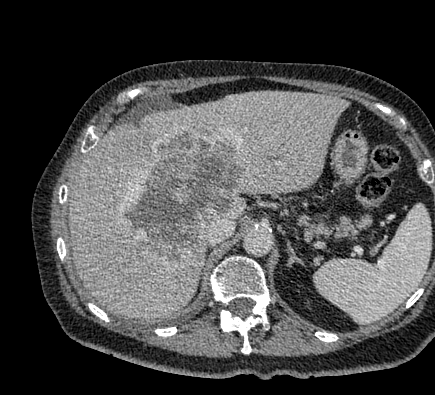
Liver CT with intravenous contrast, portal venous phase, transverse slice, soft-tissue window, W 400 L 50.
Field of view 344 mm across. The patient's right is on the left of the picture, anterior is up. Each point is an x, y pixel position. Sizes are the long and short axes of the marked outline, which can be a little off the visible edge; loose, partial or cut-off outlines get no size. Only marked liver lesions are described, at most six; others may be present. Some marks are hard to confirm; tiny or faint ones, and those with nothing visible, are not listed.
This slice shows a large hypoattenuating lesion in the liver. It is hypoattenuating to the liver parenchyma by about 45 HU (55 versus 100 HU). It is partially enhancing, ranging from about 10 to 115 HU. It lies at (190, 181).